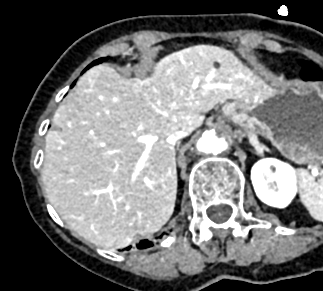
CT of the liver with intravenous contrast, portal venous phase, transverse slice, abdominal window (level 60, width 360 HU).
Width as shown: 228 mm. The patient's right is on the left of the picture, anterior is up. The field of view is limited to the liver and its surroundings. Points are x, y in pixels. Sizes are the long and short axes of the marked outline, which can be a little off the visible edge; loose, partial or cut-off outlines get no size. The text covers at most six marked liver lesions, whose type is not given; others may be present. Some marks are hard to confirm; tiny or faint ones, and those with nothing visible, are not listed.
Description: Hypoattenuating lesion in the left liver lobe, about 5 mm. It is too small to characterize. Position: (216, 64).
Summary: Hypoattenuating lesion in the left liver lobe, up to 5 mm here.